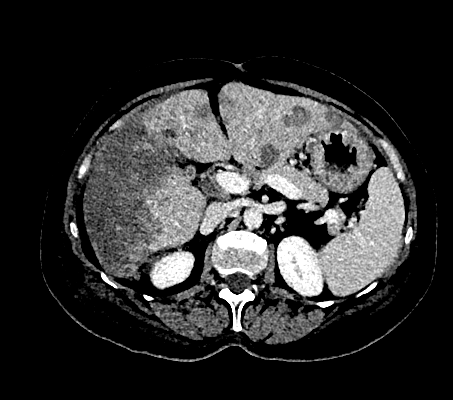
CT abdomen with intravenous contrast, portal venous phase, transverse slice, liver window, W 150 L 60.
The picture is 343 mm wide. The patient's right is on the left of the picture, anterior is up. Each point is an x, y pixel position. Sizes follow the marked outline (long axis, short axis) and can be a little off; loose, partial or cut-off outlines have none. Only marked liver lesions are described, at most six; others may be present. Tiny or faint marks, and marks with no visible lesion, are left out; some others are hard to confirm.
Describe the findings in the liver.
Five marked liver lesions are seen on this slice. (1) Large poorly enhancing, hypoattenuating mass lesion, mainly in the right lobe, subcapsular, at (119, 220). (2) Hypoattenuating lesion, 22 by 15 mm, in the left lobe, at (300, 115). (3) Round poorly enhancing, hypoattenuating focal lesion, 18 by 15 mm, in the left liver lobe, at (269, 155). (4) 14 by 11 mm oval hypoattenuating focal lesion in the left liver lobe, subcapsular, at (335, 117). (5) 10 by 8 mm round hypoattenuating focal lesion in the left liver lobe, at (202, 111).
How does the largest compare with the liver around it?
Lesion 1 measures about 35 HU against about 75 HU in the liver around it. It may consist of adjoining lesions.